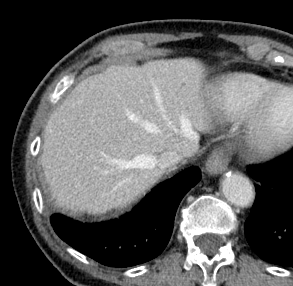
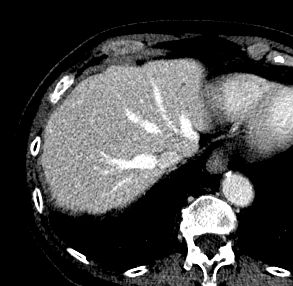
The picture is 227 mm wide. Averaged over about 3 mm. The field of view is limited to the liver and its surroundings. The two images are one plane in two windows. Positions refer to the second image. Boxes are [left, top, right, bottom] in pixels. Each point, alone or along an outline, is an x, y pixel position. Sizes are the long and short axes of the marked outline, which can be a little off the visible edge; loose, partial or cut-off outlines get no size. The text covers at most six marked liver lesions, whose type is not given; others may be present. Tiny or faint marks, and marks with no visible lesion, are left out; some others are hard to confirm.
CT abdomen with intravenous contrast, portal venous phase, transverse slice, soft-tissue window, then liver window.
Description: There is a hypoattenuating focal lesion in the left lobe, measuring about 0.5 cm. At this size it is too small to characterize. Its outline runs through 181,82 185,82 185,86 181,86.
Impression: Hypoattenuating focal lesion in the left lobe, 5 mm on this slice.